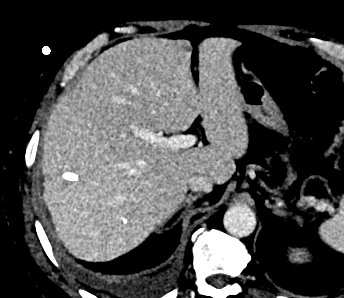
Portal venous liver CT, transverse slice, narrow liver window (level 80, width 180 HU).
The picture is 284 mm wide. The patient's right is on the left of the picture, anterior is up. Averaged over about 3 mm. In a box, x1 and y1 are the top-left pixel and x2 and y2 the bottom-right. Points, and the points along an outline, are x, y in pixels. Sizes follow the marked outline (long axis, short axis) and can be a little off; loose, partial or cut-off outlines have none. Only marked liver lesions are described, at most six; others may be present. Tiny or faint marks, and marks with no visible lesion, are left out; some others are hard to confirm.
There is a hypoattenuating lesion in the left liver lobe, abutting the liver capsule, measuring about 6 mm. Position: x1=184 y1=45 x2=190 y2=50.